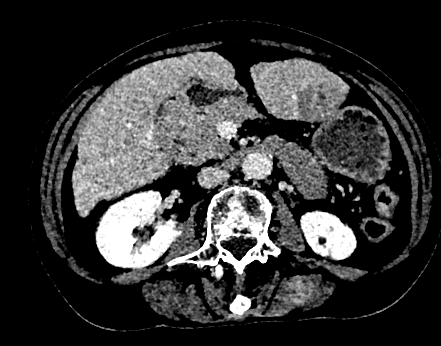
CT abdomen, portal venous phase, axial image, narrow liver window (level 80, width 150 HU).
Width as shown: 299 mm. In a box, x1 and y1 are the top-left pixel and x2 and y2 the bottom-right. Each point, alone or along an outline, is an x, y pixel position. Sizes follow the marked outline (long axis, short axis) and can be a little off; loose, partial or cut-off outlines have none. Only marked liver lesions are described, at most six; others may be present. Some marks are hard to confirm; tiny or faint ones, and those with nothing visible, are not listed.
There is a hypoattenuating mass in the left hepatic lobe, measuring about 32 by 25 mm. Its attenuation is about 75 HU; the adjacent liver is about 95 HU. Its outline runs through 321,84 335,85 342,95 341,98 331,108 327,121 321,119 307,119 302,117 297,106 299,94 308,87 317,87.